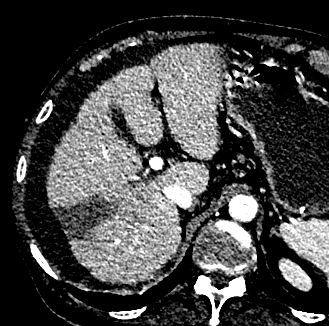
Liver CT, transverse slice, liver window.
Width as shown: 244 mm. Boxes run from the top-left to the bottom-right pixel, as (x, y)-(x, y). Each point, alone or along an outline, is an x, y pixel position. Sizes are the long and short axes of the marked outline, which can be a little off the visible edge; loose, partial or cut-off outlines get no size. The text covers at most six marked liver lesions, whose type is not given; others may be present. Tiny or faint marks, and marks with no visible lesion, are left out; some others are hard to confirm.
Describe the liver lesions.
There is a hypoattenuating lesion in the right lobe, measuring about 4.8 x 3.0 cm.
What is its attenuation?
It measures about 65 HU against about 120 HU in the liver around it.
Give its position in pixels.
Its edge follows (96, 193) (106, 199) (116, 201) (119, 206) (118, 211) (111, 219) (98, 226) (89, 237) (82, 239) (70, 237) (63, 229) (56, 216) (55, 210) (59, 207) (73, 204).